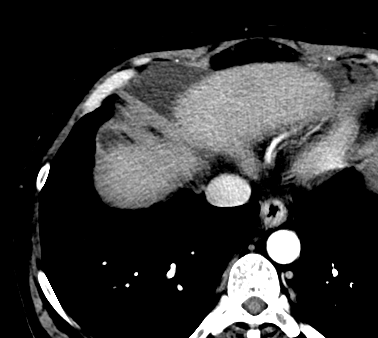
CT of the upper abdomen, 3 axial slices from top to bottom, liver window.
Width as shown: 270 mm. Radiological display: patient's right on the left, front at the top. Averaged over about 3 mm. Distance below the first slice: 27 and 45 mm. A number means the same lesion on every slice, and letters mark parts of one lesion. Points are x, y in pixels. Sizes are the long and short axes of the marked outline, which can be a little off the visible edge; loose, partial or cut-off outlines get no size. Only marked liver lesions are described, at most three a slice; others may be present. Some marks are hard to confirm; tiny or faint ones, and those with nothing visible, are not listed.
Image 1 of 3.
No liver lesion is outlined on this slice. The liver measures about 75 HU.
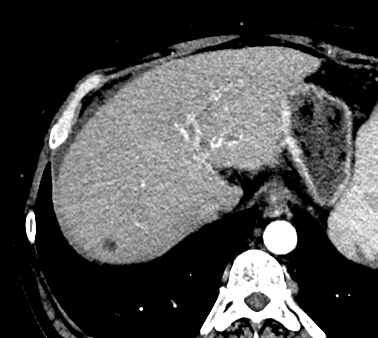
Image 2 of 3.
(1) This slice shows a hypoattenuating lesion in the right liver lobe, toward the back, about 1.1 x 0.9 cm. Its attenuation is about 20 HU; the adjacent liver is about 65 HU. Position: (109, 245).
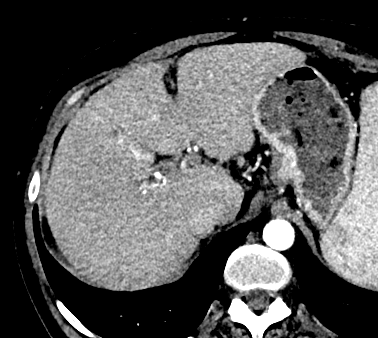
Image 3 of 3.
No liver lesion is outlined on this slice. Liver attenuation is about 75 HU.
Conclusion: One liver lesion is marked in the scan in the right lobe. It has a longest axial diameter of 11 mm over all slices, spans 10 mm from top to bottom and holds about 0.53 mL.